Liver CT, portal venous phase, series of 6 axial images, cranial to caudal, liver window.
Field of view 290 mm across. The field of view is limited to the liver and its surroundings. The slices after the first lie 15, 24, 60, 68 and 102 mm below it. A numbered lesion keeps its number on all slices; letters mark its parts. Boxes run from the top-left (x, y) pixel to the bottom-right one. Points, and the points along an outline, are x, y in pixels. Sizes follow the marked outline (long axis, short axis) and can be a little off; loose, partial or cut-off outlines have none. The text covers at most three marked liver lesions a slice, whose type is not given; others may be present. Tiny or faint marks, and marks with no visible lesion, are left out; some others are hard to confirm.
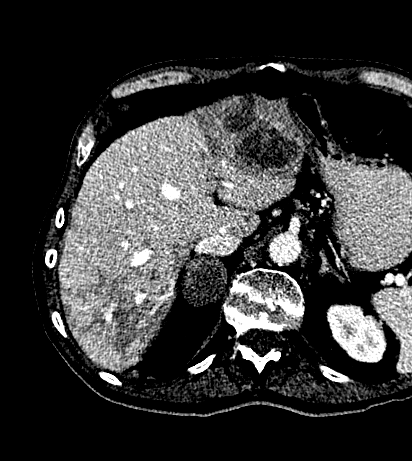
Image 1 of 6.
(1) A lobulated poorly enhancing, hypoattenuating mass is seen in the left lobe; it measures about 63 by 38 mm overall on this slice. It is hypoattenuating to the liver parenchyma by about 50 HU (55 versus 105 HU). Its outline is notched, as when neighboring lesions touch. It lies within (220, 96) to (300, 176).
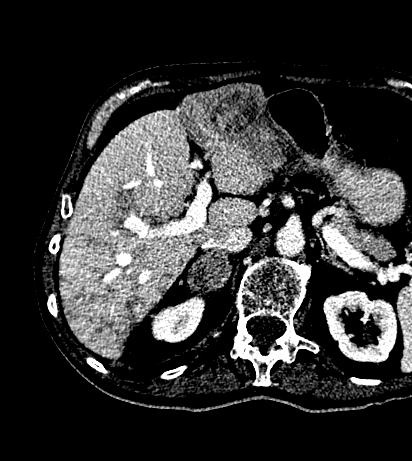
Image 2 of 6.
This slice shows five marked areas, which belong to four liver lesions. (1a) Hypoattenuating part in the left liver lobe, at (237, 114). (2) 16 by 14 mm round hypoattenuating lesion in the right liver lobe, within (116, 191) to (134, 211). (3) Slightly hypoattenuating lesion in the right liver lobe, toward the back, at (99, 327). It is larger on the slices below. Part 1a measures about 70 HU against about 100 HU in the liver around it. It is partially enhancing, ranging from about 35 to 105 HU.
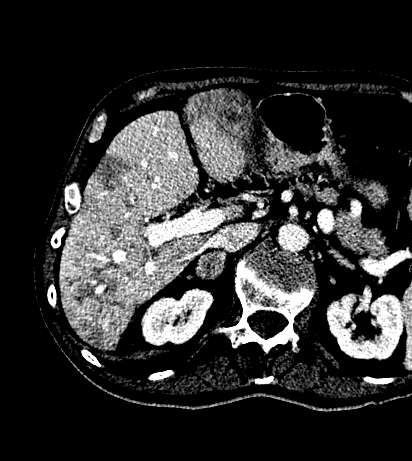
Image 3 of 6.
This slice shows five marked areas, which belong to four liver lesions. (4) Round hypoattenuating lesion, in the right liver lobe, anteriorly, at (110, 173). This slice passes near its upper end. (1) Hypoattenuating lesion, in the left lobe, at (237, 114). It is larger on the slices above. (3a) Hypoattenuating part, in the right liver lobe, at (86, 293). Lesion 4 is hypoattenuating to the liver parenchyma by about 40 HU (85 versus 125 HU).
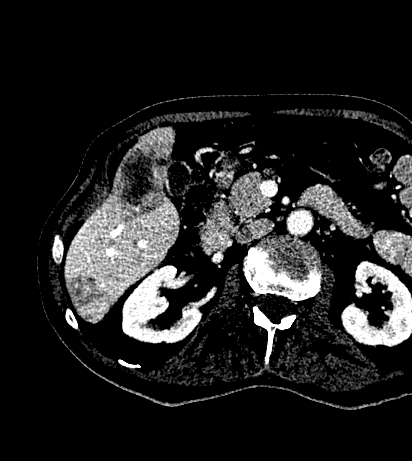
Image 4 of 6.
This slice shows three marked liver lesions. (4) 45 by 30 mm ovoid hypoattenuating mass lesion in the right lobe, within (117, 150) to (162, 213). (3) 27 by 22 mm hypoattenuating lesion in the right liver lobe, within (69, 277) to (104, 307). (5) Hypoattenuating lesion in the right hepatic lobe, toward the back, at (90, 316). Lesion 4 is hypoattenuating to the liver parenchyma by about 60 HU (55 versus 115 HU). It enhances only in part.
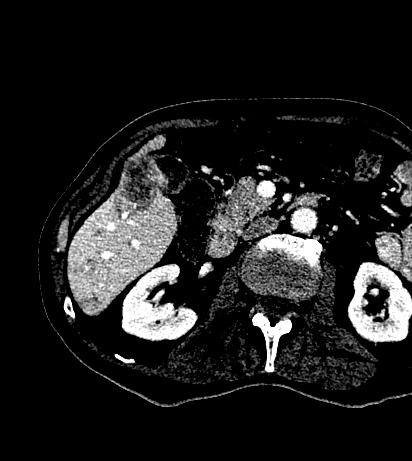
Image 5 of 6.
Two marked liver lesions are seen on this slice. (4) 38 by 23 mm poorly enhancing, hypoattenuating lesion in the right hepatic lobe, within (121, 157) to (154, 210). (3) Hypoattenuating lesion, in the right hepatic lobe, posteriorly, at (93, 301). This slice passes near its lower end. Lesion 4's attenuation is about 60 HU; the adjacent liver is about 115 HU.
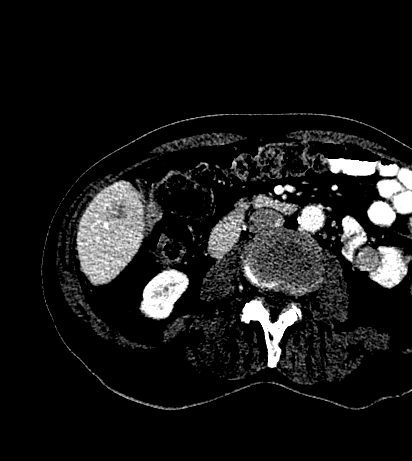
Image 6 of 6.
(6) A hypoattenuating lesion is seen in the right liver lobe. This slice passes near its upper end. Location on the image: (119, 209).
Impression: These slices show seven marked liver lesions in both lobes.